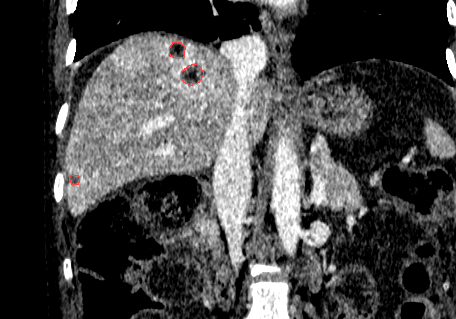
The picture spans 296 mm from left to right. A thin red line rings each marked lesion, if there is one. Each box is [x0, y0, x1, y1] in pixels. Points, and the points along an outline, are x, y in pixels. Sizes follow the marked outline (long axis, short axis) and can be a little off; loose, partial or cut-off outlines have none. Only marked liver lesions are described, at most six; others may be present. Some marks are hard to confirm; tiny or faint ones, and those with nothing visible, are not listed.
CT abdomen with intravenous contrast, portal venous phase, coronal reconstruction, liver window, W 180 L 100.
Three focal liver lesions are marked on this plane. (1) Poorly enhancing, hypoattenuating lesion, 14 by 12 mm, in the liver, at (193, 74). (2) 10 by 10 mm hypoattenuating lesion in the right hepatic lobe, at (177, 50). (3) Hypoattenuating lesion, 6 mm, in the right hepatic lobe, at (74, 179). At this size, lesion 3 is too small to characterize. Lesion 1 measures about 45 HU against about 125 HU in the liver around it.